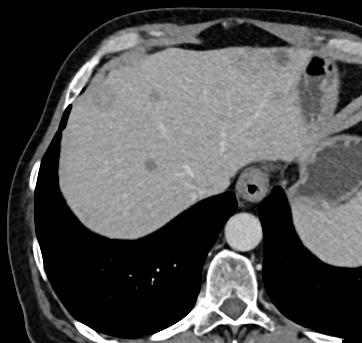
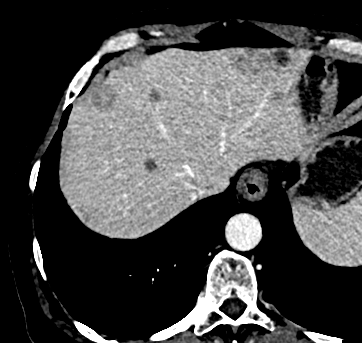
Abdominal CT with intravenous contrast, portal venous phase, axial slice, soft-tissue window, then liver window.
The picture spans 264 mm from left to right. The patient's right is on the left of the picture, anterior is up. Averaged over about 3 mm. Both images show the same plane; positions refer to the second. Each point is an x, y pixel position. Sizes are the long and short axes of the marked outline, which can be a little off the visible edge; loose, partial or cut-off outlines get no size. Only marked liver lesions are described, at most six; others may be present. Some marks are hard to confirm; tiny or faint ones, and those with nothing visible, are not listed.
Findings: This slice shows five marked liver lesions. (1) Hypoattenuating lesion, in the left hepatic lobe, abutting the liver capsule, at (251, 64). (2) Round mildly hypoattenuating lesion, 20 x 19 mm, mainly in the right lobe, at (102, 96). (3) Hypoattenuating lesion in the left liver lobe, at (277, 97). It is larger on the slices above. (4) 10 x 9 mm poorly enhancing, hypoattenuating focal lesion in the liver, at (150, 165). (5) 9 mm hypoattenuating lesion in the liver, at (154, 96). Lesion 5 is too small to characterize. Lesion 1's attenuation is about 80 HU; the adjacent liver is about 100 HU. It is partially enhancing, ranging from about 35 to 100 HU.
Impression: Five liver lesions in both lobes on this slice. All are hypoattenuating to the liver.